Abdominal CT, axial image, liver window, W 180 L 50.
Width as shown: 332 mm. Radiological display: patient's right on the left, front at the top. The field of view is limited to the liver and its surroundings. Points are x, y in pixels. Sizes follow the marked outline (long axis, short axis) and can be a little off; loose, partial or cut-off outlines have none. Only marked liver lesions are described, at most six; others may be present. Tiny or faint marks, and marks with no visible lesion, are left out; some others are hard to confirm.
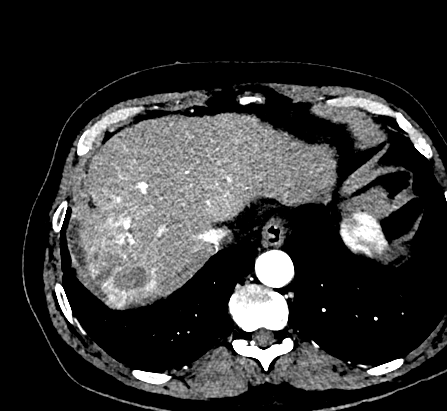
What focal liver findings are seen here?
A lobulated hypoattenuating lesion is seen in the right liver lobe.
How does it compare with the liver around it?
It measures about 50 HU against about 75 HU in the liver around it. It could be a cluster of lesions or two adjacent lesions that have merged.
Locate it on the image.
Location on the image: (110, 267).